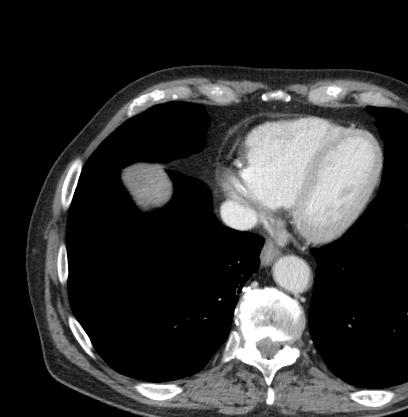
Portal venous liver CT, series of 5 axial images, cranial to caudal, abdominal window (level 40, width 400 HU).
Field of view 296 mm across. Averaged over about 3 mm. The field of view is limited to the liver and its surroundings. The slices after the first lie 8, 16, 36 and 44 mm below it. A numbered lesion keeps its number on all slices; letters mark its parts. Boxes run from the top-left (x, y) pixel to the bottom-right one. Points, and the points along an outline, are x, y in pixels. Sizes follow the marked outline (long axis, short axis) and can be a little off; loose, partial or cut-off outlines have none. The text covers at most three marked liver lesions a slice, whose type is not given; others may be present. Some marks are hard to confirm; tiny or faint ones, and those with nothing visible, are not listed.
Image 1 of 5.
(1) Lesion mostly in the right hepatic lobe, subcapsular. It lies at (145, 180).
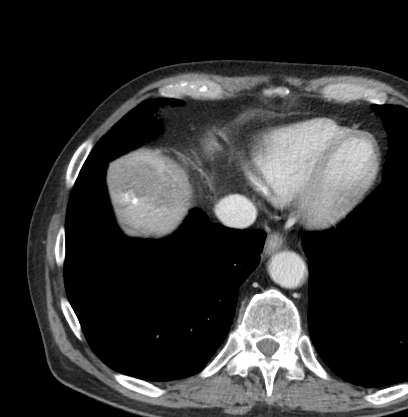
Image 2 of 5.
(1) There is a hypoattenuating mass lesion mostly in the right hepatic lobe, measuring about 5.4 x 2.4 cm. Its attenuation is about 70 HU; the adjacent liver is about 95 HU. It lies within (113, 164) to (186, 206).
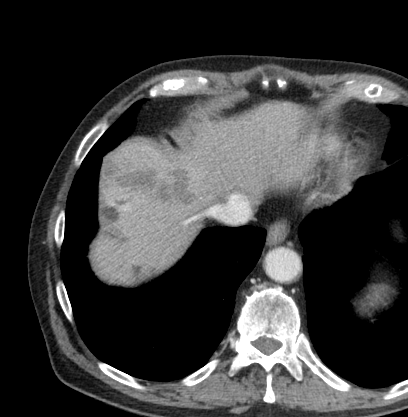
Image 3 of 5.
Two focal liver lesions are marked on this slice. (1) Lobulated hypoattenuating, poorly enhancing lesion mainly in the right lobe, 5.8 x 2.5 cm overall, within (116, 168) to (193, 203). (2) Rounded hypoattenuating lesion, 1.4 x 1.2 cm, in the right liver lobe, subcapsular, within (101, 206) to (118, 221). Lesion 1 measures about 60 HU against about 95 HU in the liver around it. Its outline is notched, as when neighboring lesions touch.
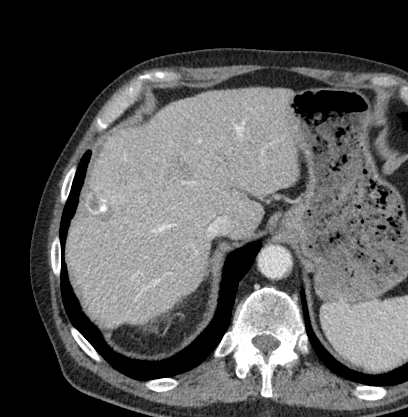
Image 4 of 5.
Two focal liver lesions are marked on this slice. (1) Hypoattenuating lesion, in the liver, at (177, 169). It is larger on the slices above. (2) Hypoattenuating lesion, in the right lobe, at (93, 205). Lesion 1 is hypoattenuating to the liver parenchyma by about 20 HU (85 versus 105 HU).
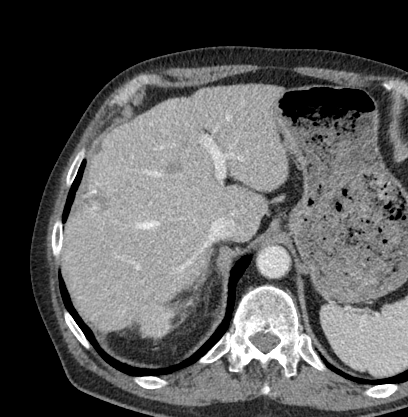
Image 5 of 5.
This slice shows at least two marked liver lesions. (2) 1.9 x 1.3 cm ovoid hypoattenuating lesion in the right liver lobe, within (83, 192) to (107, 211). (1) Ovoid hypoattenuating focal lesion in the liver, at (174, 167). It is larger on the slices above. Lesion 2 is hypoattenuating to the liver parenchyma by about 30 HU (80 versus 110 HU).
Conclusion: Two marked liver lesions are seen on these slices.